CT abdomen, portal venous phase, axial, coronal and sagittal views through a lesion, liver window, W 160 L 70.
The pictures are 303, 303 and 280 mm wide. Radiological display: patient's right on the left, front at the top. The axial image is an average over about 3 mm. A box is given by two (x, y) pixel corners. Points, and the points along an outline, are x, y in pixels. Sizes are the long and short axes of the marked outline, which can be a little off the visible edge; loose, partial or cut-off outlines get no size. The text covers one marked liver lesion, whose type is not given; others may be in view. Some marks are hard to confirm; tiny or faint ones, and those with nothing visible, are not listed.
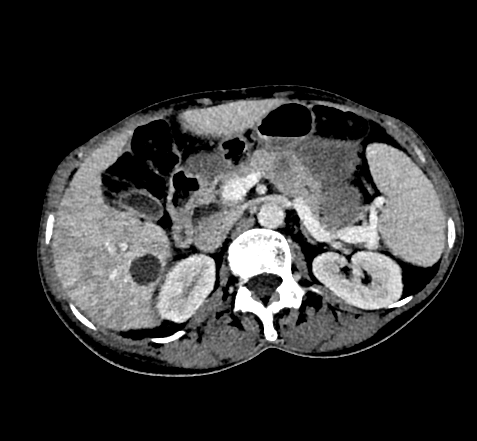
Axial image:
A rounded hypoattenuating lesion is seen in the right hepatic lobe; it measures about 21 x 19 mm on this slice. It measures about 25 HU against about 95 HU in the liver around it. It is well defined. Outline: (145, 255) (156, 257) (159, 261) (160, 271) (156, 279) (152, 282) (148, 284) (139, 284) (133, 279) (130, 273) (130, 267) (135, 259).
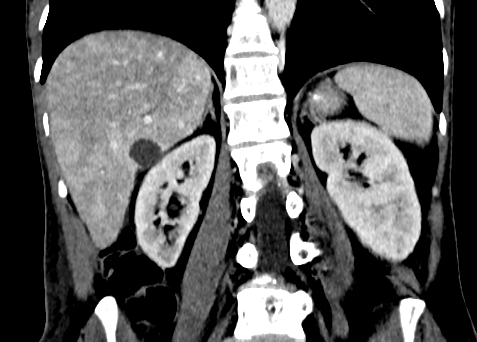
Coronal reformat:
20 x 17 mm. Its edge follows (139, 139) (152, 140) (159, 147) (160, 157) (155, 163) (139, 164) (133, 160) (130, 155) (130, 148) (133, 143).
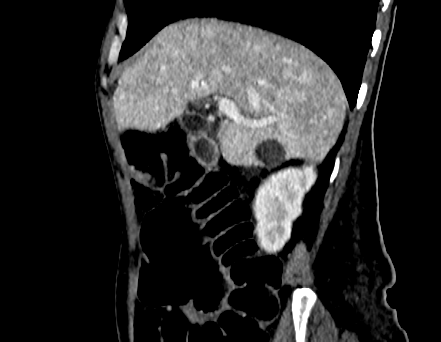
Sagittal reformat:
19 x 17 mm. Its outline runs through (267, 139) (277, 140) (283, 147) (284, 157) (278, 163) (265, 164) (256, 157) (255, 150) (258, 143).
Impression: The lesion spans 20 mm transverse, 19 mm anteroposterior and 17 mm craniocaudal, volume about 3.4 mL.